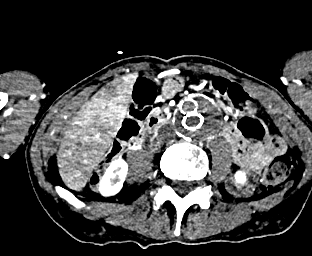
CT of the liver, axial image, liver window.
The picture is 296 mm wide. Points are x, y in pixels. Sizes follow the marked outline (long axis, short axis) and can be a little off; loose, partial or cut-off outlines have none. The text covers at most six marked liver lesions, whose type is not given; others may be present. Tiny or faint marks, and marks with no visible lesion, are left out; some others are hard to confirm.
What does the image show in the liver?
A hypoattenuating lesion is seen mostly in the right hepatic lobe.
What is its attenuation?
It measures about 70 HU against about 95 HU in the liver around it.
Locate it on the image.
Position: (113, 89).